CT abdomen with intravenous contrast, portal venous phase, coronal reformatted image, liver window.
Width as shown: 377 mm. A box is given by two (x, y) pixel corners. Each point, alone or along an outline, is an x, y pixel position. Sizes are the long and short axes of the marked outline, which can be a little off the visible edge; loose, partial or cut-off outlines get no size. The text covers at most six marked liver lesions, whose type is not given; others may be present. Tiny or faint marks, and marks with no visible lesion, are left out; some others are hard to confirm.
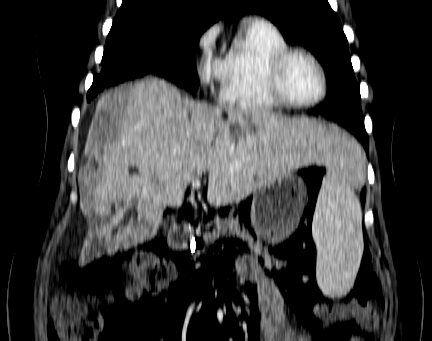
This plane shows at least seven marked areas, which belong to at least three liver lesions. (1a) Large lobulated hypoattenuating part mainly in the right lobe, at (103, 229). (1b) Mildly hypoattenuating part, in the right hepatic lobe, at (105, 131). (1c) Hypoattenuating part in the left hepatic lobe, at (239, 128). (1d) Hypoattenuating part, in the right lobe, at (90, 167). (2) 9 by 7 mm hypoattenuating focal lesion in the right lobe, outline (129, 166) (135, 166) (136, 169) (135, 174) (130, 174). (1e) Hypoattenuating part, 10 by 5 mm, in the left lobe, outline (223, 109) (225, 109) (227, 119) (223, 119) (222, 116). Lesion 2 is too small to characterize. Part 1a's attenuation is about 55 HU; the adjacent liver is about 80 HU. It enhances only in part, measuring from about 30 to 80 HU. Its outline is notched, as when neighboring lesions touch.